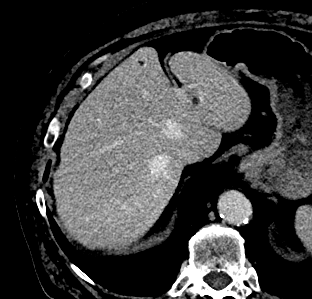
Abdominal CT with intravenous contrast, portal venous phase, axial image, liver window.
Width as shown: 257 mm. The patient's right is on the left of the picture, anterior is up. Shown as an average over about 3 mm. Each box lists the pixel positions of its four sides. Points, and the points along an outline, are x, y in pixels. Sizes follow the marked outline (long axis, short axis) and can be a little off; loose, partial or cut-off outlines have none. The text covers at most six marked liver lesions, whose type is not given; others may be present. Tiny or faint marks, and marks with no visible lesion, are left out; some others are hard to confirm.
Description: This slice shows a hypoattenuating lesion in the liver, about 5 mm. It is too small to characterize. Its outline runs through (140, 60) (143, 61) (142, 65) (140, 65) (138, 62).
Summary: Hypoattenuating lesion in the liver, 5 mm on this slice.